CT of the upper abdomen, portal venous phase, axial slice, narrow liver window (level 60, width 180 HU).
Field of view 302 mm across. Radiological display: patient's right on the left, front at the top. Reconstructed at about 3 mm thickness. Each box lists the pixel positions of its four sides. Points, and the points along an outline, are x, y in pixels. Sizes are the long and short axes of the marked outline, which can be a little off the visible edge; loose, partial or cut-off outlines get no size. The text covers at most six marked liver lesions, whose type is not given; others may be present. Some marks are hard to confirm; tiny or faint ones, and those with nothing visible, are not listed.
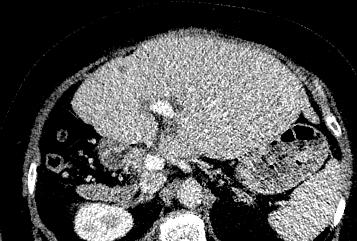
FINDINGS: This slice shows a hypoattenuating focal lesion in the liver. Location on the image: (121, 69).
IMPRESSION: Hypoattenuating focal lesion in the liver on this slice.